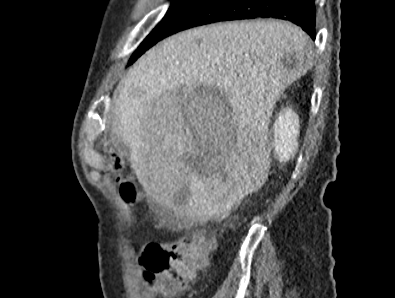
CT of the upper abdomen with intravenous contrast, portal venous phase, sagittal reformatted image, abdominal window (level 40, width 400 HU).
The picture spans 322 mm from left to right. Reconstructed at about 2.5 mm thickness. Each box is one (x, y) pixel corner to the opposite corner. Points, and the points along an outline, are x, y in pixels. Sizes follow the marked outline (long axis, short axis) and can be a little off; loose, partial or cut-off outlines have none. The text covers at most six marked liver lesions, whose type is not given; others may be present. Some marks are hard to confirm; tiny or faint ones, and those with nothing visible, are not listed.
This plane shows four marked areas, which belong to three liver lesions. (1a) Large hypoattenuating part in the right lobe, at (192, 160). (2) Round hypoattenuating lesion, 17 x 16 mm, in the right hepatic lobe, posteriorly, within (280, 50) to (299, 69). (1b) 11 x 9 mm hypoattenuating part in the right hepatic lobe, anteriorly, within (131, 88) to (144, 98). (3) Hypoattenuating lesion, in the right lobe, at (198, 40). Only its margin lies in this plane. Part 1a's attenuation is about 75 HU; the adjacent liver is about 110 HU. It is partially enhancing, ranging from about 30 to 105 HU.